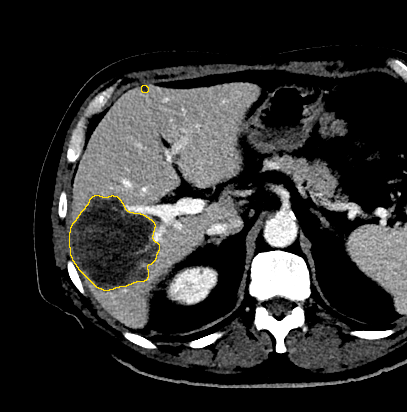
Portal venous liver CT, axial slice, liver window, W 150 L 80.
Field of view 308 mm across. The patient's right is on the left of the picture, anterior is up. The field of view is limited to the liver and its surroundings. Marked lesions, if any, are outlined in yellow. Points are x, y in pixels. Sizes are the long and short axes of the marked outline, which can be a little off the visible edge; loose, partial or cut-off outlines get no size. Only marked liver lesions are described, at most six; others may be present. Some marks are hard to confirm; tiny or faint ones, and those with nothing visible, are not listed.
Description: This slice shows two marked liver lesions. (1) Round hypoattenuating lesion, 74 x 66 mm, in the right liver lobe, at (112, 247). (2) Hypoattenuating focal lesion, 5 mm, in the right liver lobe, anteriorly, at (144, 88). At this size, lesion 2 is too small to characterize. Lesion 1 is hypoattenuating to the liver parenchyma by about 60 HU (30 versus 90 HU).
IMPRESSION: Multiple liver lesions in the right lobe, up to 7.4 cm here.